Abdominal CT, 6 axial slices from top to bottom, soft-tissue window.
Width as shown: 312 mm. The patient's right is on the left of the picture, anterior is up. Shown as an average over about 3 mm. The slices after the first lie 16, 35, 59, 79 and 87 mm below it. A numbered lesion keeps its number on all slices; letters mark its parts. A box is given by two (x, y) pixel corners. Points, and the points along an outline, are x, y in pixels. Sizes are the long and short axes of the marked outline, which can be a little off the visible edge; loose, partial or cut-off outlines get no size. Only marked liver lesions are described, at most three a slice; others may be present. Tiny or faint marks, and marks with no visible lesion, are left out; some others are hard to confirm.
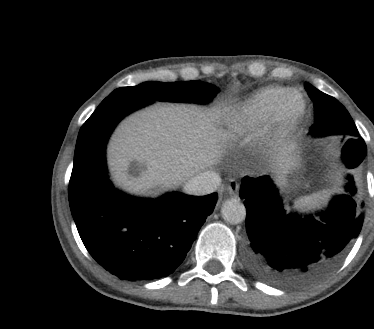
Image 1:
(1) A rounded hypoattenuating lesion is seen in the right liver lobe; it measures about 17 by 16 mm on this slice. It is hypoattenuating to the liver parenchyma by about 60 HU (30 versus 90 HU). Its margin is well defined. Location on the image: (127, 160)-(146, 177).
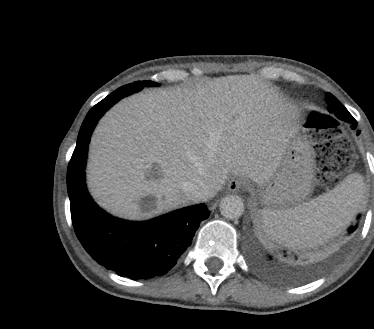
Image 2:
Two focal liver lesions are marked on this slice. (2) 18 by 15 mm hypoattenuating lesion in the right hepatic lobe, within (138, 195)-(157, 212). (3) 18 by 15 mm rounded hypoattenuating lesion in the liver, within (144, 163)-(164, 181). Lesion 2's attenuation is about 25 HU; the adjacent liver is about 85 HU. It is well defined.
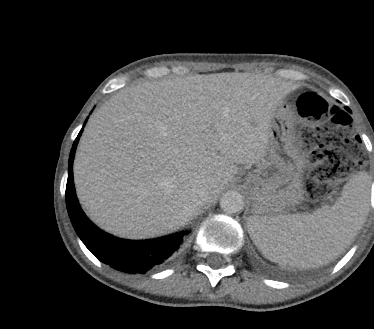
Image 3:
(4) There is a hypoattenuating lesion in the left lobe. This slice passes near its lower end. Position: (253, 123).
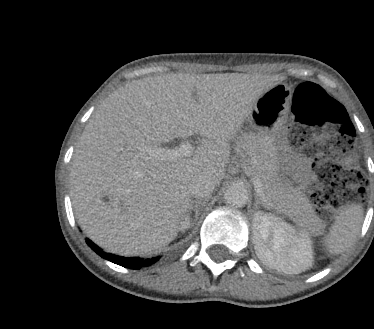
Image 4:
(5) A hypoattenuating lesion is seen in the right lobe. It is larger on the slices below. Position: (106, 198).
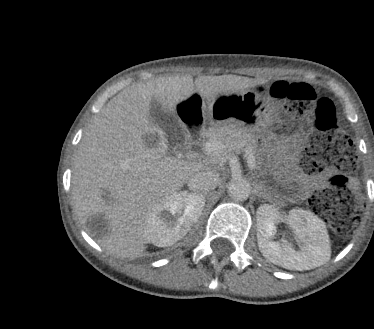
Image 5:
This slice shows three marked liver lesions. (6) Round hypoattenuating lesion, 25 by 22 mm, in the right hepatic lobe, toward the back, within (85, 212)-(110, 240). (7) 16 by 15 mm round hypoattenuating focal lesion in the liver, within (142, 131)-(160, 148). (5) Hypoattenuating focal lesion, in the right hepatic lobe, at (107, 196). It is larger on the slices above. Lesion 6 measures about 35 HU against about 90 HU in the liver around it.
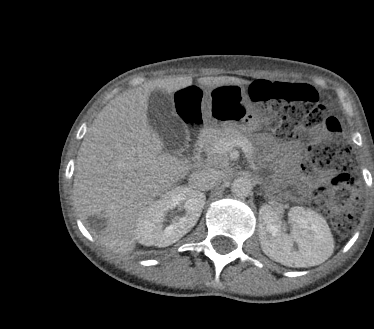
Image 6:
(6) There is a hypoattenuating focal lesion in the right liver lobe, posteriorly. It measures about 35 HU against about 90 HU in the liver around it. Location on the image: (96, 224).
Impression: These slices show seven marked liver lesions in both lobes.